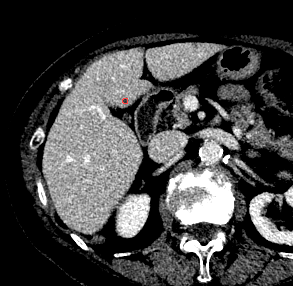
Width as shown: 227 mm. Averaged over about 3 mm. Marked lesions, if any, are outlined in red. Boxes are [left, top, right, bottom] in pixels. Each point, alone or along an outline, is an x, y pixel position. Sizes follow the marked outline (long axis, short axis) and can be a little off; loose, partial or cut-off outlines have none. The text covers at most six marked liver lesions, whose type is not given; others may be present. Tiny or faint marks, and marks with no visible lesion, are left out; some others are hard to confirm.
CT abdomen with intravenous contrast, portal venous phase, transverse slice, liver window, W 180 L 100.
{"findings": "Hypoattenuating lesion in the liver, about 3 mm. It is too small to characterize.", "impression": "Hypoattenuating lesion in the liver, up to 3 mm here."}